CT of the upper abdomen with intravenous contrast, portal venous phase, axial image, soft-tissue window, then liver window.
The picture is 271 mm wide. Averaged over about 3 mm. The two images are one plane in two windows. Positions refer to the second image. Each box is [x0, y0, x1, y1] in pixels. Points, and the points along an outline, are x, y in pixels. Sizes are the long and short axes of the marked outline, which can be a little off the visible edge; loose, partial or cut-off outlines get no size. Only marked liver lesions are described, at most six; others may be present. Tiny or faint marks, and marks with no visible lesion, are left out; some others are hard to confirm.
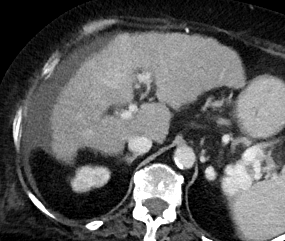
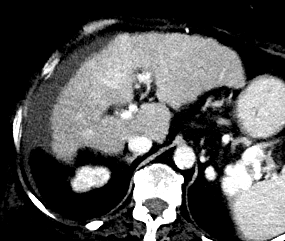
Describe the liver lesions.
A slightly hyperattenuating lesion is seen in the liver. It is larger on the slices above.
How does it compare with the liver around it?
Its attenuation is about 100 HU; the adjacent liver is about 85 HU.
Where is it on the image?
Position: (108, 70).